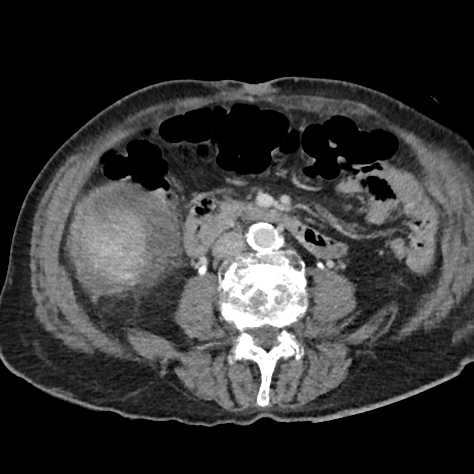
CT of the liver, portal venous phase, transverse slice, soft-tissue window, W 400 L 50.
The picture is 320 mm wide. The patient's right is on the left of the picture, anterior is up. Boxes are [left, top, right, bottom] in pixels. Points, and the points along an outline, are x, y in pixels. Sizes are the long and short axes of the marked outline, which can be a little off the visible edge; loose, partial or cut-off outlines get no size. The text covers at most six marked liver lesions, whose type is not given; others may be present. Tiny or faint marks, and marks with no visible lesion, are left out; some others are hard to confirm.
There is a round mass in the right lobe, measuring about 7.6 x 6.8 cm. It enhances only in part, measuring from about 20 to 115 HU. Location on the image: [71, 185, 173, 294].